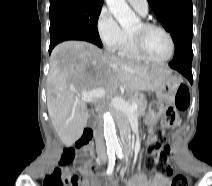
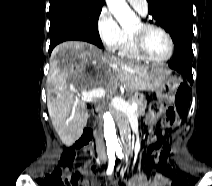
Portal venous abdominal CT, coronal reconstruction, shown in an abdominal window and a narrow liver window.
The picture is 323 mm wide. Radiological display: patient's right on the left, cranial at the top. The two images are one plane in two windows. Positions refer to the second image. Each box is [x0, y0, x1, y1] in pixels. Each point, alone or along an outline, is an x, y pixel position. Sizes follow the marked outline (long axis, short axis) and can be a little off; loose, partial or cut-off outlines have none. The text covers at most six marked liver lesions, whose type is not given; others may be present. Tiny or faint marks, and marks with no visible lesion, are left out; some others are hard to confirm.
- Findings: Four focal liver lesions are marked on this plane. (1) 98 by 66 mm hypoattenuating mass lesion in the liver, within [57, 47, 117, 90]. (2) Lesion with heterogeneous enhancement in the left hepatic lobe, at (153, 72). (3) Hypoattenuating lesion, in the right lobe, at (52, 95). This plane passes near its edge. (4) Hypoattenuating lesion, in the right hepatic lobe, at (80, 108).
- Appearance: Lesion 1 is hypoattenuating to the liver parenchyma by about 25 HU (85 versus 110 HU).
- Impression: Four liver lesions in both lobes, the largest 9.8 cm on this plane.